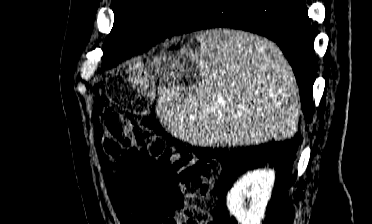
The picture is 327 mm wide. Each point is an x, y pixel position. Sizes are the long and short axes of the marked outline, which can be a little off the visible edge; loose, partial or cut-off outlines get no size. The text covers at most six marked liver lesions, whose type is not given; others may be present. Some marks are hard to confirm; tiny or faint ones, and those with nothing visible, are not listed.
Portal venous liver CT, sagittal reconstruction, liver window.
Findings: This plane shows a large lobulated poorly enhancing, hypoattenuating lesion in the right hepatic lobe. Its attenuation is about 60 HU; the adjacent liver is about 90 HU. It could be a cluster of lesions or two adjacent lesions that have merged. Location on the image: (178, 68).
Conclusion: Large lobulated poorly enhancing, hypoattenuating lesion in the right hepatic lobe.